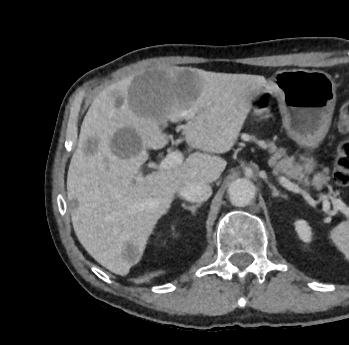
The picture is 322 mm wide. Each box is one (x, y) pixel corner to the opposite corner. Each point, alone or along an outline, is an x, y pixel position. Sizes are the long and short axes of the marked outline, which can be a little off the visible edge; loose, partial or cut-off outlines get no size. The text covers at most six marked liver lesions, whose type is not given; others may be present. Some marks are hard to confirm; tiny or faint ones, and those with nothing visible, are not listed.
Portal venous liver CT, axial image, soft-tissue window.
FINDINGS: This slice shows five marked areas, which belong to four liver lesions. (1) Poorly enhancing, hypoattenuating lesion, 87 x 55 mm, in the liver, within (110, 63) to (202, 121). (2a) Rounded hypoattenuating part, 31 x 30 mm, in the right hepatic lobe, within (110, 126) to (142, 158). (3) Hypoattenuating, poorly enhancing lesion, in the right lobe, toward the back, at (130, 253). This slice passes near its lower end. (2b) 19 x 13 mm ovoid poorly enhancing, hypoattenuating part in the right lobe, within (83, 137) to (98, 154). (4) 11 x 10 mm round hypoattenuating, poorly enhancing focal lesion in the right lobe, within (67, 199) to (78, 209). Lesion 1 measures about 40 HU against about 100 HU in the liver around it.
IMPRESSION: Multiple liver lesions in both lobes, up to 8.7 cm here. All are hypoattenuating to the liver.